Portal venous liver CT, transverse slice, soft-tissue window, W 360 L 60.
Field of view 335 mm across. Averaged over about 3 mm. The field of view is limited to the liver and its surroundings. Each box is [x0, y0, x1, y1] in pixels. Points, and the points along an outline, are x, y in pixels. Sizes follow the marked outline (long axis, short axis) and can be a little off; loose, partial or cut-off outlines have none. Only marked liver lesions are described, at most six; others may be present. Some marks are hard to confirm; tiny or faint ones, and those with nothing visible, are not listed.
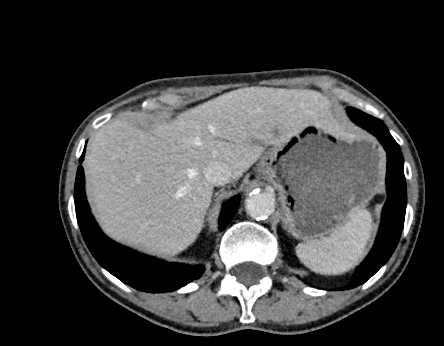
On this image: This slice shows a hypoattenuating lesion in the left hepatic lobe. This slice passes near its lower end. Position: (276, 132).
Impression: Hypoattenuating lesion in the left hepatic lobe.